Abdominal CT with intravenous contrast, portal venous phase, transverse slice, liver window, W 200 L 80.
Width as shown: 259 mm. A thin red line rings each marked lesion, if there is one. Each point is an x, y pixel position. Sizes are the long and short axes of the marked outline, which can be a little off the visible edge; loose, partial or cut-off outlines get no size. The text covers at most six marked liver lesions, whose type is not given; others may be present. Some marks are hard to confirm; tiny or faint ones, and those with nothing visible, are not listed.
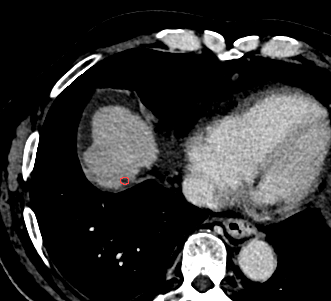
- Findings: A hypoattenuating lesion is seen in the right hepatic lobe; it measures about 6 mm on this slice. It is too small to characterize.
- Impression: Hypoattenuating lesion in the right hepatic lobe, 6 mm on this slice.